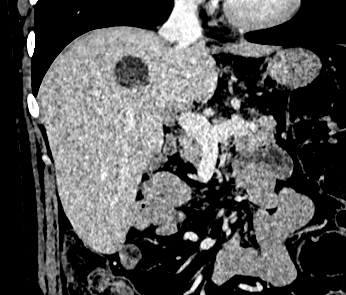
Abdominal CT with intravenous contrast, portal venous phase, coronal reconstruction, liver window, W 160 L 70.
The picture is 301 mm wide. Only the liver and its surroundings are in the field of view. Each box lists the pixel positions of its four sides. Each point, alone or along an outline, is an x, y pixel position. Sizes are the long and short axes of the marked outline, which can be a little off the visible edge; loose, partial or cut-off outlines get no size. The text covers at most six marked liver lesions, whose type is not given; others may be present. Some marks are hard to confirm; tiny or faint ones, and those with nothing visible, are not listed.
- Findings: This plane shows a rounded hypoattenuating lesion mainly in the right lobe, about 31 x 29 mm.
- Appearance: Its attenuation is about 35 HU; the adjacent liver is about 100 HU. Its margin is well defined.
- Position: left=114, top=55, right=147, bottom=87.
- Impression: Rounded hypoattenuating lesion mainly in the right lobe, 3.1 cm on this plane.